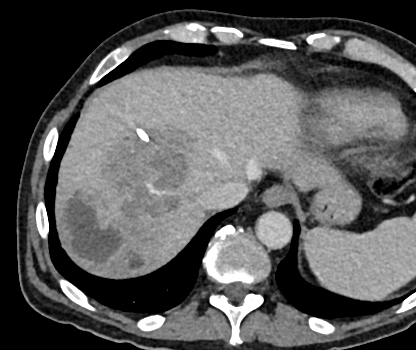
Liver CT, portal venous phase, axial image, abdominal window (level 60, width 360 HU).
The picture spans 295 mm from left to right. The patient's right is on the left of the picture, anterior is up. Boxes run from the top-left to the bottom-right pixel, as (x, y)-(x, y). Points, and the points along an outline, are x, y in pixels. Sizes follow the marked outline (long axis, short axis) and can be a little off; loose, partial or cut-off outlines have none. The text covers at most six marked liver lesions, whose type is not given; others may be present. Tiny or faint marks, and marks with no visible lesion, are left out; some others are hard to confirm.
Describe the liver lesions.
Hypoattenuating mass mostly in the right hepatic lobe, about 11.8 x 7.2 cm overall.
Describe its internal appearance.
Its attenuation is about 65 HU; the adjacent liver is about 100 HU. It enhances only in part, measuring from about 20 to 95 HU. It may consist of adjoining lesions.
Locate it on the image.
It lies within (60, 128)-(192, 275).